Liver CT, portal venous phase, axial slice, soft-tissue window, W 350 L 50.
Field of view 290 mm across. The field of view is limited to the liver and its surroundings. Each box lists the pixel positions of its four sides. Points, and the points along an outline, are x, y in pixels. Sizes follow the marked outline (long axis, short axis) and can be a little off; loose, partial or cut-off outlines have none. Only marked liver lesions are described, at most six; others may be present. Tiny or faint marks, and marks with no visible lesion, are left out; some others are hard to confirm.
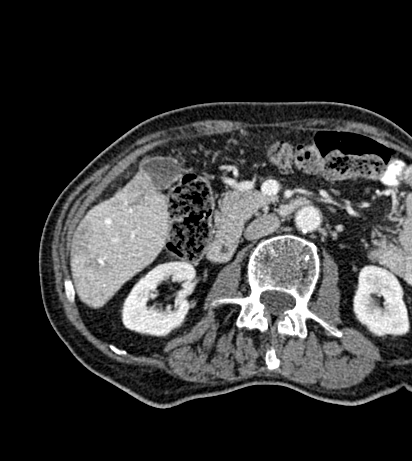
{"findings": "This slice shows a hypoattenuating lesion in the right hepatic lobe.", "appearance": "It measures about 95 HU against about 125 HU in the liver around it.", "position": "(84, 234).", "impression": "Hypoattenuating lesion in the right hepatic lobe."}